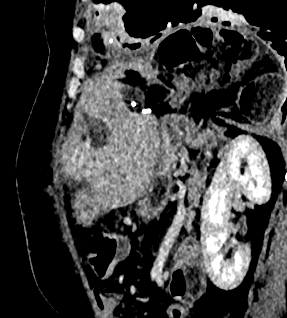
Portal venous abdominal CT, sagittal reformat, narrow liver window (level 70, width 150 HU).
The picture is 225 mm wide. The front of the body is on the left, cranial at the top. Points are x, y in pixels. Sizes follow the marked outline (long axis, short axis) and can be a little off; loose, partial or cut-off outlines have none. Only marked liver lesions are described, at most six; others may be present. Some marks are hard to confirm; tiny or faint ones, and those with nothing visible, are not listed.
Findings: This plane shows an oval hypoattenuating, poorly enhancing lesion in the liver, about 31 x 20 mm. Its attenuation is about 40 HU; the adjacent liver is about 80 HU.
Impression: Oval hypoattenuating, poorly enhancing lesion in the liver, up to 3.1 cm here.